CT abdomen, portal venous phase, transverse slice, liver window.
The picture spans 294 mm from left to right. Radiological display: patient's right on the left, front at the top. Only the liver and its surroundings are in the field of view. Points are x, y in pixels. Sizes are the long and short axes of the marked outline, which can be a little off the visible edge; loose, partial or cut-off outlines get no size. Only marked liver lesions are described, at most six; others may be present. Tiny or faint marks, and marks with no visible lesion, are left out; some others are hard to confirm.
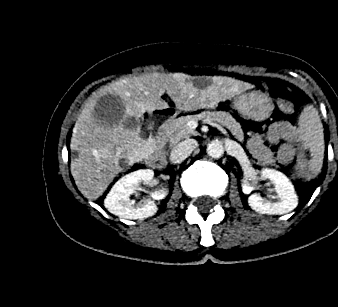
Description: At least three marked liver lesions are seen on this slice. (1) Poorly enhancing, hypoattenuating mass lesion, 4.4 x 3.0 cm, in the right liver lobe, toward the front, at (109, 111). (2) Hypoattenuating, poorly enhancing lesion, 1.6 x 1.2 cm, in the left liver lobe, abutting the liver capsule, at (200, 82). (3) 0.9 cm hypoattenuating lesion in the right liver lobe, at (123, 162). Lesion 1's attenuation is about 50 HU; the adjacent liver is about 100 HU.
Summary: Multiple liver lesions in both lobes, up to 4.4 cm here. All are hypoattenuating to the liver.